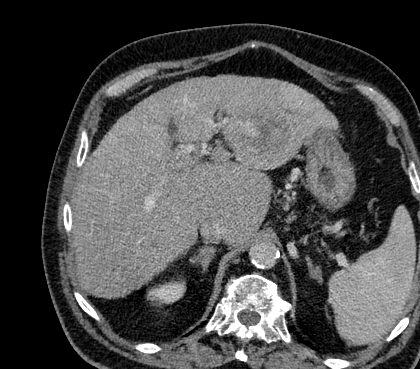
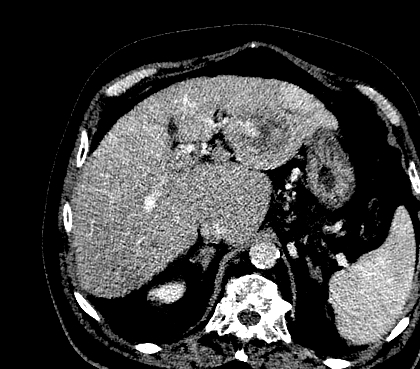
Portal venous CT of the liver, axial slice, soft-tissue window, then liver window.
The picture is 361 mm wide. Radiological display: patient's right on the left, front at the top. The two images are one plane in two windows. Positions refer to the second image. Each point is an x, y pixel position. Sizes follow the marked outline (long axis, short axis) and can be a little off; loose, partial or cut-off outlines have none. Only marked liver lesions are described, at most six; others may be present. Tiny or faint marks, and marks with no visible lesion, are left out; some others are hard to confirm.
FINDINGS: This slice shows a slightly hypoattenuating mass lesion in the left liver lobe, about 5.3 x 4.4 cm. It measures about 70 HU against about 85 HU in the liver around it.
Conclusion: Slightly hypoattenuating mass lesion in the left liver lobe, up to 5.3 cm here.